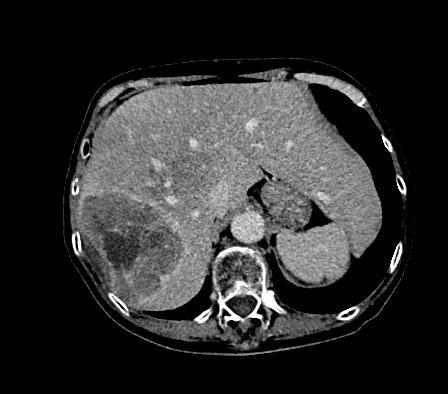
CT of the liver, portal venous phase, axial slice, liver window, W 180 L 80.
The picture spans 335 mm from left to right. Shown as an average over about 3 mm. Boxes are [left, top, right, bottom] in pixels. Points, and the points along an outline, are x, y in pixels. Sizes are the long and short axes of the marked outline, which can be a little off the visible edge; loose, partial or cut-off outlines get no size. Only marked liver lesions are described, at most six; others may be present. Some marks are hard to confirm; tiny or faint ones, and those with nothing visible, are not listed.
Findings: Hypoattenuating mass in the right liver lobe, about 8.9 x 6.0 cm. It is hypoattenuating to the liver parenchyma by about 30 HU (55 versus 85 HU). Outline: 110,193 123,195 133,201 152,207 170,225 181,241 182,252 176,264 168,273 161,277 160,285 153,294 141,302 127,302 117,295 114,290 115,272 103,253 100,243 87,231 84,225 84,199 89,196 100,196.
Impression: Hypoattenuating mass in the right liver lobe, 8.9 cm on this slice.